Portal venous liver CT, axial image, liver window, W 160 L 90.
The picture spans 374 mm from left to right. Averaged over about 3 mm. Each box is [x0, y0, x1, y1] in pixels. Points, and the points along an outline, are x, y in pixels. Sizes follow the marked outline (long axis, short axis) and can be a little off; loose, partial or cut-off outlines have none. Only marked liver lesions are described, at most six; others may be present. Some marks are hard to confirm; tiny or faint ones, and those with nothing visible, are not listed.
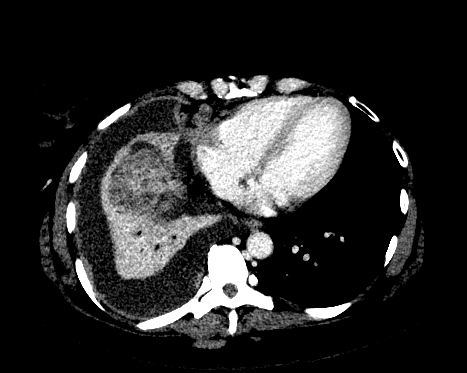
- Findings: A lesion is seen mainly in the right lobe. This slice passes near its upper end.
- Position: It lies at (144, 191).
- Impression: Lesion mainly in the right lobe.